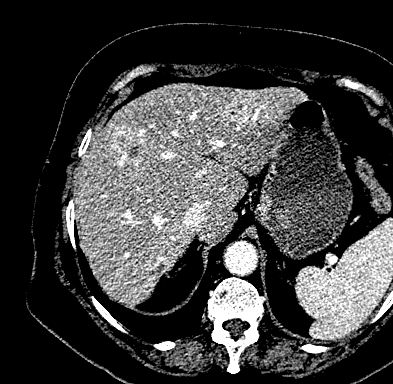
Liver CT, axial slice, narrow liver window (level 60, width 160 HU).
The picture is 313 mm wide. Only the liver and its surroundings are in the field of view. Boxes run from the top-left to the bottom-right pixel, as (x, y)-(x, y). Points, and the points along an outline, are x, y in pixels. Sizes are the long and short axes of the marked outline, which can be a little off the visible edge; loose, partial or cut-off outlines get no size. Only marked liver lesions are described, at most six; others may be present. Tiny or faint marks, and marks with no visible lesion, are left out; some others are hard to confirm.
On this image: Two marked liver lesions are seen on this slice. (1) Hypoattenuating lesion in the liver, at (132, 150). (2) 10 by 8 mm rounded hypoattenuating focal lesion in the right hepatic lobe, posteriorly, subcapsular, outline (160, 264) (164, 264) (166, 267) (166, 271) (163, 274) (158, 274) (156, 272) (156, 269). Lesion 1 is hypoattenuating to the liver parenchyma by about 30 HU (55 versus 85 HU).
Conclusion: Multiple liver lesions.